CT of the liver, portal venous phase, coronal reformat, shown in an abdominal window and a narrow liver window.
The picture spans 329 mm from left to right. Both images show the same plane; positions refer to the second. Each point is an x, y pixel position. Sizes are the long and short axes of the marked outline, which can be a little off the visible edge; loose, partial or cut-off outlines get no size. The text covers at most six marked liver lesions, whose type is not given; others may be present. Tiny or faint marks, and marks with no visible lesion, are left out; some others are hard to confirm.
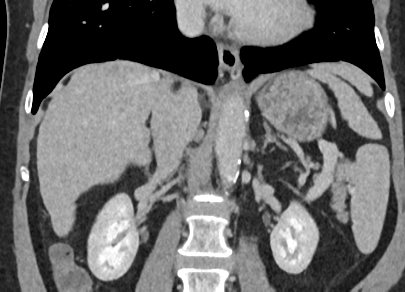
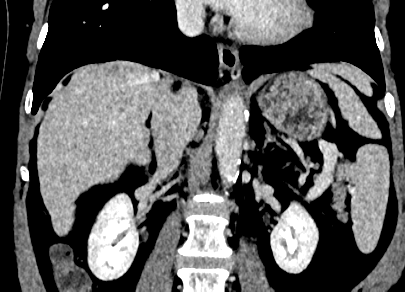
Description: This plane shows a hypoattenuating lesion in the right lobe. It lies at (113, 68).
Conclusion: Hypoattenuating lesion in the right lobe.